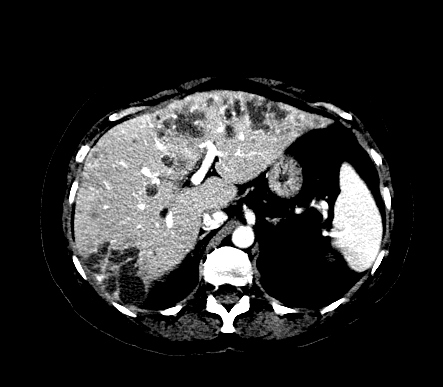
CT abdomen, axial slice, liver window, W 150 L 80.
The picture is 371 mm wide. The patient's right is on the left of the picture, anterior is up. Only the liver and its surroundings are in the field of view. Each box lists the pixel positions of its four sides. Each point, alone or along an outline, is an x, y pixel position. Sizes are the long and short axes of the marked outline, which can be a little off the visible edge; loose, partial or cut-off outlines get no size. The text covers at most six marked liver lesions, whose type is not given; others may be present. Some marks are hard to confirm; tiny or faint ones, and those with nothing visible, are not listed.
This slice shows at least eight marked areas, which belong to at least five liver lesions. (1) Hypoattenuating mass lesion, 62 x 46 mm, in the right hepatic lobe, outline (105, 242) (108, 242) (111, 245) (118, 248) (134, 246) (139, 250) (138, 254) (139, 274) (144, 285) (144, 296) (140, 302) (128, 305) (124, 304) (116, 295) (109, 294) (96, 286) (85, 274) (81, 266) (82, 258) (96, 251) (98, 247). (2a) Large hypoattenuating part, in the left hepatic lobe, subcapsular, at (268, 115). (2b) Hypoattenuating part, 44 x 33 mm, mostly in the left hepatic lobe, outline (186, 102) (190, 102) (191, 106) (194, 109) (201, 109) (204, 111) (205, 120) (203, 125) (204, 127) (203, 136) (193, 141) (189, 141) (183, 137) (169, 138) (165, 136) (159, 136) (157, 133) (157, 127) (161, 118) (173, 107) (180, 106). (3) 21 x 8 mm hypoattenuating focal lesion in the liver, outline (165, 156) (168, 156) (176, 161) (183, 160) (185, 162) (185, 167) (180, 168) (175, 164) (171, 166) (167, 166) (162, 161) (162, 158). (4) Hypoattenuating focal lesion, 10 x 10 mm, in the right hepatic lobe, outline (149, 185) (154, 185) (156, 187) (155, 194) (149, 195) (147, 193) (146, 189) (147, 186). (2c) Oval hypoattenuating part, 10 x 7 mm, in the left lobe, outline (227, 125) (230, 125) (232, 127) (233, 134) (231, 136) (226, 135) (225, 127). Lesion 1 measures about 35 HU against about 95 HU in the liver around it. Its attenuation is heterogeneous, from about 5 to 90 HU.